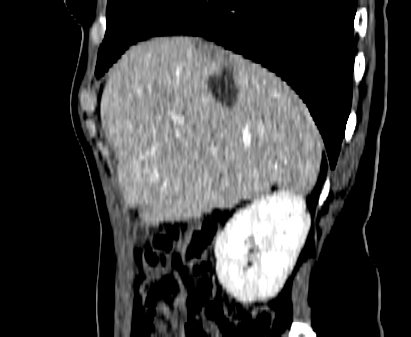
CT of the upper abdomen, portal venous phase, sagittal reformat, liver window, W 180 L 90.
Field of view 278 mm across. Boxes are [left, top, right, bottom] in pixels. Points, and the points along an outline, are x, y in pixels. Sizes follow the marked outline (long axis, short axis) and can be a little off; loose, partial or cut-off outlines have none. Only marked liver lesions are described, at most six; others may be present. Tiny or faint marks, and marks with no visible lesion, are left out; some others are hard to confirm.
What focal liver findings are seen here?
One marked liver lesion appears as two separate parts on this plane. (1a) 28 x 21 mm ovoid poorly enhancing, hypoattenuating part in the right hepatic lobe, within [208, 67, 238, 106]. (1b) Hypoattenuating part in the right liver lobe, at (211, 52).
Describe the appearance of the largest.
Part 1a measures about 45 HU against about 110 HU in the liver around it. It is well defined.